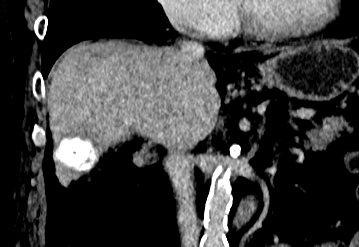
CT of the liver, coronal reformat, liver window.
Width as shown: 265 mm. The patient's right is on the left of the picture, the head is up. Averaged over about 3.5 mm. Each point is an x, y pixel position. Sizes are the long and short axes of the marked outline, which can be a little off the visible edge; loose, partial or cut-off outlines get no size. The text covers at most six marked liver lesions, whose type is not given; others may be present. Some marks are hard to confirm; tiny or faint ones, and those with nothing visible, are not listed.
On this image: A hyperattenuating lesion is seen in the right liver lobe, subcapsular; it measures about 32 by 26 mm on this plane. It is heterogeneous. It contains markedly hyperattenuating material (over 500 HU).
Impression: Hyperattenuating lesion, 3.2 cm, in the right liver lobe.